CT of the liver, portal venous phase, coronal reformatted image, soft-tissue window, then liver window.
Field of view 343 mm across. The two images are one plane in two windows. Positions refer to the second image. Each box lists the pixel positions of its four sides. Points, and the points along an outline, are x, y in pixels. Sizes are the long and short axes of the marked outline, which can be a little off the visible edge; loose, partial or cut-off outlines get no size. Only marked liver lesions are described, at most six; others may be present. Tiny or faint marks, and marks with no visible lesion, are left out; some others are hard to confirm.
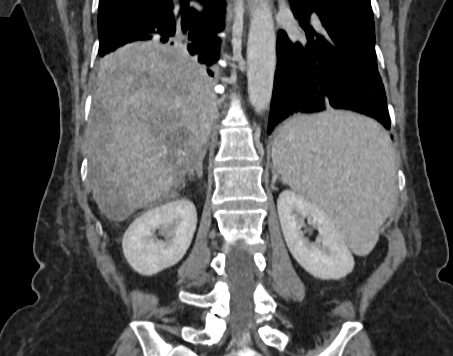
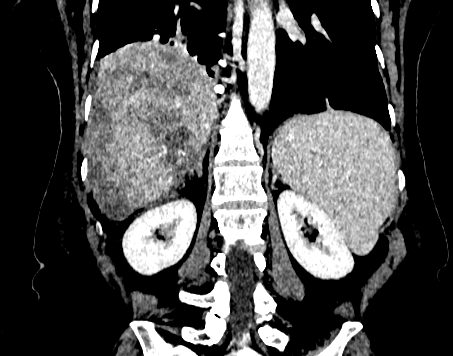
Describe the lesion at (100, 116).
Hypoattenuating lesion in the right lobe. It measures about 45 HU against about 65 HU in the liver around it.
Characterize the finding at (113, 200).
Large lobulated hypoattenuating lesion in the right liver lobe, abutting the liver capsule. Its attenuation is about 40 HU; the adjacent liver is about 65 HU. Its outline is notched, as when neighboring lesions touch.
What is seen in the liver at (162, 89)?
Large mildly hypoattenuating lesion mostly in the right hepatic lobe. It measures about 60 HU against about 75 HU in the liver around it. Its outline is notched, as when neighboring lesions touch.